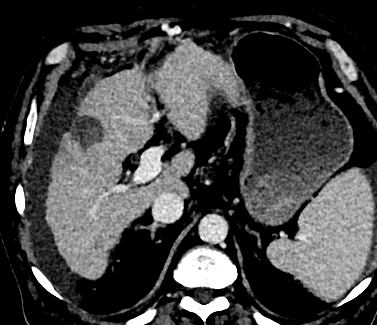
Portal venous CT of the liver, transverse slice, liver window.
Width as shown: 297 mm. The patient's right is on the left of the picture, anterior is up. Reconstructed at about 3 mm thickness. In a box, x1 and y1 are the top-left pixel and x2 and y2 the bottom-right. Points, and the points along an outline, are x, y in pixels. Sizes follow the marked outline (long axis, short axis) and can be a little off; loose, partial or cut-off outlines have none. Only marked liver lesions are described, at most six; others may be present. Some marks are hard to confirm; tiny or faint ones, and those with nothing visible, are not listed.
A rounded hypoattenuating, poorly enhancing focal lesion is seen mostly in the right hepatic lobe; it measures about 28 by 26 mm on this slice. Its attenuation is about 40 HU; the adjacent liver is about 90 HU. Outline: 83,115 96,118 100,122 104,130 102,140 86,148 81,147 71,138 70,135 70,128 74,121 77,117.